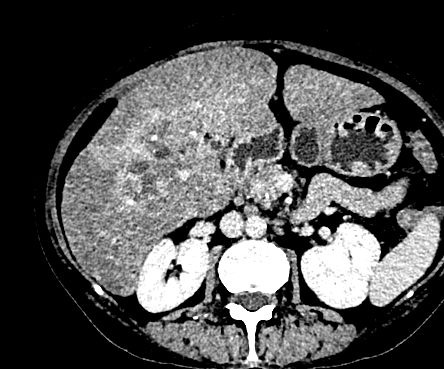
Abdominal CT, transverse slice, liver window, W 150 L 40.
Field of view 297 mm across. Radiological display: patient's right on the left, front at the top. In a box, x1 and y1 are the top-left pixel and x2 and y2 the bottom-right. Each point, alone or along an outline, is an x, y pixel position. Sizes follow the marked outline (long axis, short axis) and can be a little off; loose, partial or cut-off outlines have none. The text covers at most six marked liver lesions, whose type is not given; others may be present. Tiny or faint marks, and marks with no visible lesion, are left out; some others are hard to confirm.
- Findings: This slice shows at least three marked areas that join into one lesion outside it. (1a) Large heterogeneous part, mostly in the right hepatic lobe, at (91, 186). (1b) Hypoattenuating part mainly in the right lobe, at (119, 127). (1c) Hypoattenuating part in the liver, at (183, 150).
- Appearance: Part 1a may consist of adjoining lesions.